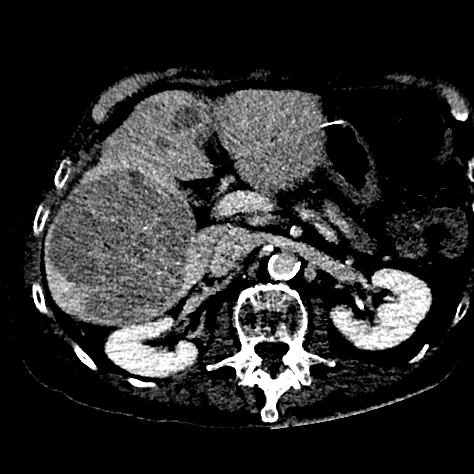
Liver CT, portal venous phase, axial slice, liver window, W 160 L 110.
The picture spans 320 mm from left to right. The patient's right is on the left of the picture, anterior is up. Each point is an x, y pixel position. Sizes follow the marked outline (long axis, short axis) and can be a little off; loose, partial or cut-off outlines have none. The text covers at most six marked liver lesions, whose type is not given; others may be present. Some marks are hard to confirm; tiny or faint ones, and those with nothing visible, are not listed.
FINDINGS: Three focal liver lesions are marked on this slice. (1) 102 by 92 mm rounded hypoattenuating lesion mainly in the right lobe, at (123, 244). (2) 20 by 16 mm hypoattenuating focal lesion in the liver, at (187, 117). (3) Hypoattenuating lesion, 9 by 7 mm, in the liver, at (161, 143). Lesion 1 measures about 95 HU against about 125 HU in the liver around it.
IMPRESSION: Three liver lesions, the largest 10.2 cm on this slice. All are hypoattenuating to the liver.